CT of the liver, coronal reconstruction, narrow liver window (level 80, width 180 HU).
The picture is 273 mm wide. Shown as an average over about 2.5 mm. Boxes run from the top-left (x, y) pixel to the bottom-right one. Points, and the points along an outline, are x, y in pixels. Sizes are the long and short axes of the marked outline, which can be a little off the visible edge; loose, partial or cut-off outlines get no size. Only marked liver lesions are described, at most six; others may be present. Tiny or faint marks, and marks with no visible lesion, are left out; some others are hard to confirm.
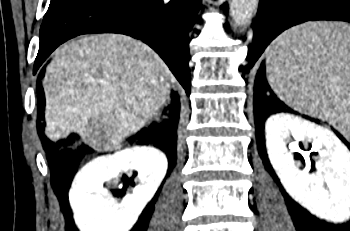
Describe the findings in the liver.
This plane shows a hypoattenuating lesion in the right hepatic lobe, about 28 x 24 mm.
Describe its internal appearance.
Its attenuation is about 90 HU; the adjacent liver is about 115 HU.
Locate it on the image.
Its outline runs through 92,117 103,117 112,123 114,127 115,138 113,143 108,147 98,148 86,139 85,126 88,119.